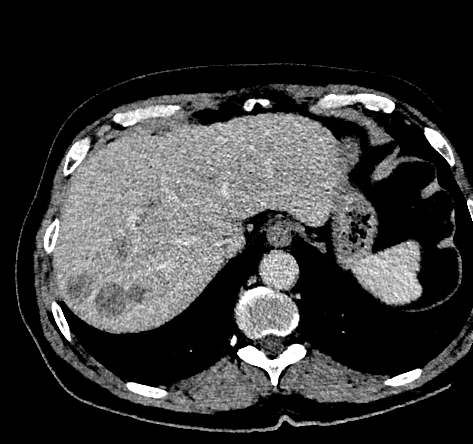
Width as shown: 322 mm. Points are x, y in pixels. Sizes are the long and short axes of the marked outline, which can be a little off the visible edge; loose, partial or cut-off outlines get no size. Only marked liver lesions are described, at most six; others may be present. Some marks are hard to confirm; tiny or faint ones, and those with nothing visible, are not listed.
Portal venous CT of the liver, axial image, liver window, W 180 L 60.
There are three marked areas on this slice; they are parts of two liver lesions. (1a) Hypoattenuating, poorly enhancing part, 37 x 23 mm, in the right liver lobe, posteriorly, at (111, 300). (1b) Rounded hypoattenuating part, 21 x 18 mm, in the right lobe, toward the back, at (78, 288). (2) Hypoattenuating lesion, 15 x 14 mm, in the right lobe, at (122, 246). Part 1a's attenuation is about 50 HU; the adjacent liver is about 85 HU.